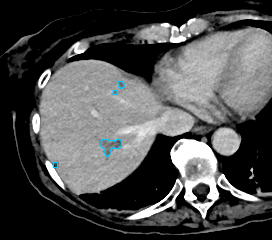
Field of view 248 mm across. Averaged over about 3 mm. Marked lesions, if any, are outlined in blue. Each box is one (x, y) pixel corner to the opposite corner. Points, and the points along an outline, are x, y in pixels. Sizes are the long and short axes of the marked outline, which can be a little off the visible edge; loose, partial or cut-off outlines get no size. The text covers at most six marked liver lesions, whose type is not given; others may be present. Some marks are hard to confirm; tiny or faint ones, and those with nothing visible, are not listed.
Portal venous liver CT, axial image, narrow liver window (level 90, width 200 HU).
Findings: Four marked liver lesions are seen on this slice. (1) Hypoattenuating focal lesion, 1.8 x 1.1 cm, in the right hepatic lobe, at (107, 145). (2) 0.6 x 0.4 cm hypoattenuating lesion in the right lobe, toward the front, at (121, 84). (3) Hypoattenuating lesion, 0.4 cm, in the right liver lobe, toward the back, at (55, 164). (4) Hypoattenuating lesion, 0.3 cm, in the right hepatic lobe, at (115, 92). Lesions 2, 3 and 4 are too small to characterize. Lesion 1 is hypoattenuating to the liver parenchyma by about 30 HU (85 versus 115 HU).
Summary: Four liver lesions in the right lobe, the largest 1.8 cm on this slice. All are hypoattenuating to the liver.